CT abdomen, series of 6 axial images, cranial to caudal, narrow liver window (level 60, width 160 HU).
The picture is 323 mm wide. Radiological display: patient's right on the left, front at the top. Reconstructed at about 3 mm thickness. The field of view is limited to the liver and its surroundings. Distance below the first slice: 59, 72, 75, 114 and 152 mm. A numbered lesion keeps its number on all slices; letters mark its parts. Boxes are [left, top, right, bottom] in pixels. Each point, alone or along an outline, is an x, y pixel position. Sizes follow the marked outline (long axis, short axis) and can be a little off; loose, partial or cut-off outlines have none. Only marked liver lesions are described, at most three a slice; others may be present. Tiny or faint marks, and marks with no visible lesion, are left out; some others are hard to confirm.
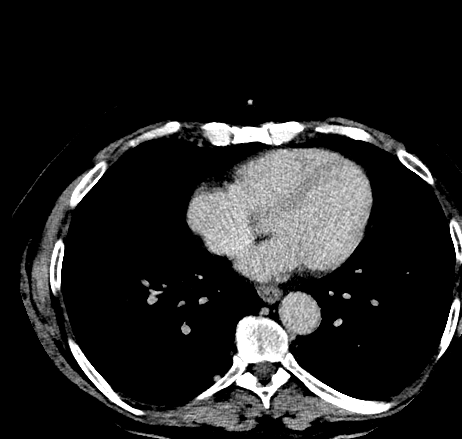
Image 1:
No marked lesion here.
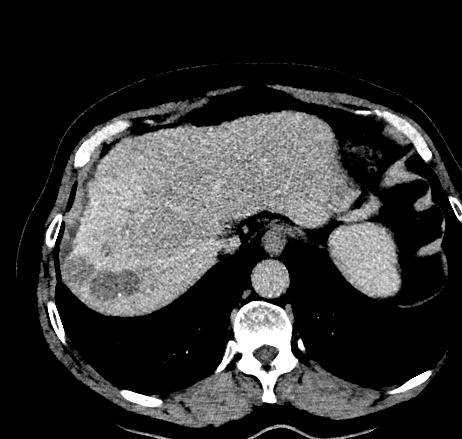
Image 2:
(1) A lobulated hypoattenuating lesion is seen in the right lobe, posteriorly; it measures about 5.5 x 2.2 cm overall on this slice. It measures about 55 HU against about 85 HU in the liver around it. It could be a cluster of lesions or two adjacent lesions that have merged. Its bounding box is [64, 256, 140, 300].
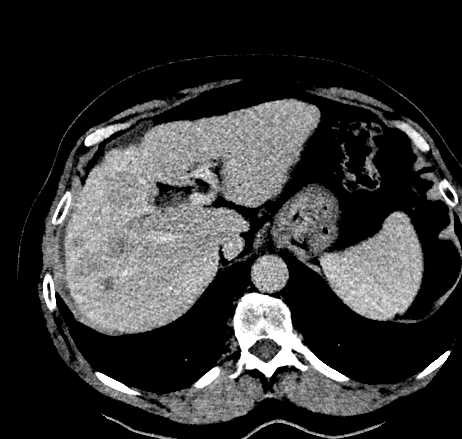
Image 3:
This slice shows at least four marked liver lesions. (2) 2.4 x 2.4 cm rounded slightly hypoattenuating lesion in the right lobe, within [106, 172, 135, 205]. (3) 1.6 x 1.4 cm rounded mildly hypoattenuating lesion in the right lobe, within [110, 235, 131, 254]. (1) Rounded hypoattenuating focal lesion, in the right hepatic lobe, posteriorly, at (108, 284). It is larger on the slices above. Lesion 2 measures about 75 HU against about 90 HU in the liver around it.
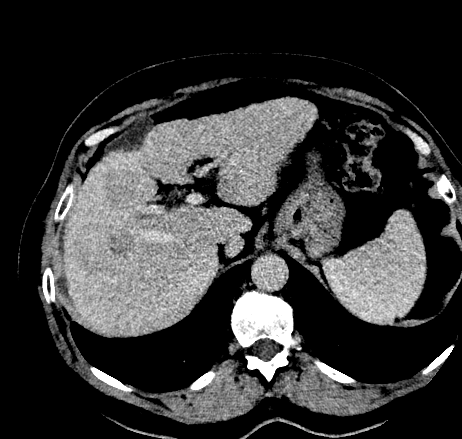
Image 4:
Two focal liver lesions are marked on this slice. (2) 2.7 x 2.6 cm mildly hypoattenuating lesion in the right liver lobe, within [105, 170, 138, 204]. (3) 1.7 x 1.5 cm rounded hypoattenuating lesion in the right lobe, within [109, 234, 131, 254]. Lesion 2 is hypoattenuating to the liver parenchyma by about 10 HU (75 versus 85 HU).
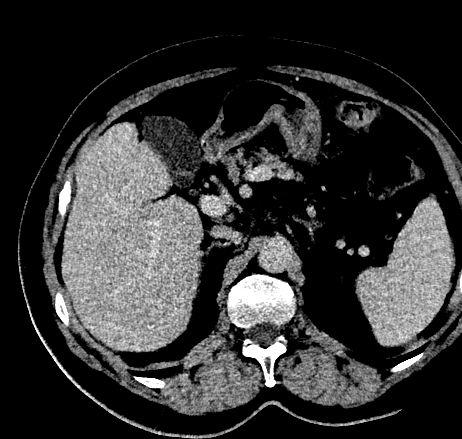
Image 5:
No liver lesion is outlined on this slice.
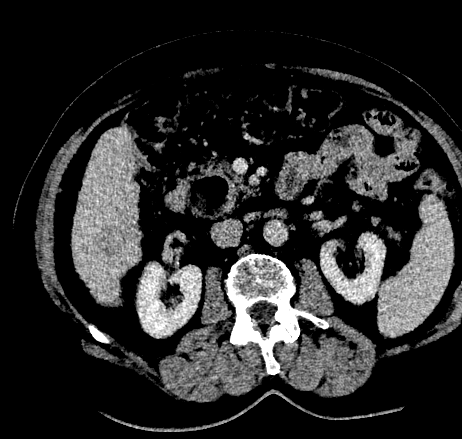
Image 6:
(4) Round faintly hypoattenuating lesion in the right lobe, about 2.1 x 2.0 cm. Its attenuation is about 70 HU; the adjacent liver is about 80 HU. Its bounding box is [96, 228, 124, 255].
Conclusion: Five marked liver lesions are seen on these slices in the right lobe. The largest has a longest axial diameter of 55 mm over all slices, spans 28 mm from top to bottom and holds about 17 mL.